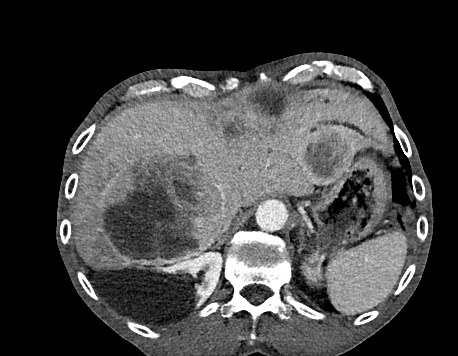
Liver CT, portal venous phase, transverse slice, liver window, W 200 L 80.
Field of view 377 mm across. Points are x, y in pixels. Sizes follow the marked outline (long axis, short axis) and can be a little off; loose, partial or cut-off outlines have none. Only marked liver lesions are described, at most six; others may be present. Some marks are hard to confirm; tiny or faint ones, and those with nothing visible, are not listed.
This slice shows four marked liver lesions. (1) Rounded hypoattenuating mass, 100 x 89 mm, mostly in the right hepatic lobe, at (163, 209). (2) 40 x 34 mm hypoattenuating lesion in the left liver lobe, at (325, 157). (3) Poorly enhancing, hypoattenuating mass in the left lobe, at (268, 99). This slice passes near its upper end. (4) Hypoattenuating focal lesion, in the left lobe, at (234, 128). Lesion 1 measures about 45 HU against about 90 HU in the liver around it. It enhances only in part, measuring from about 15 to 90 HU.